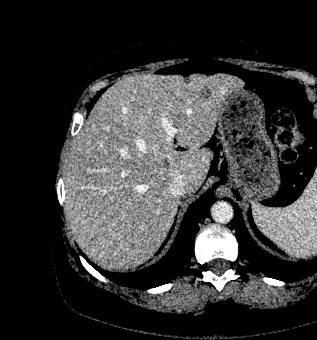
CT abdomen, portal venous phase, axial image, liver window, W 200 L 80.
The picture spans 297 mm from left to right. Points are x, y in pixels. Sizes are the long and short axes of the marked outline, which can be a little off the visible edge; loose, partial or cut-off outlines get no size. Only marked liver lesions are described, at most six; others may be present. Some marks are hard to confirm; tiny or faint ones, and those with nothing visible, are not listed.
This slice shows at least two marked liver lesions. (1) Round poorly enhancing, hypoattenuating focal lesion, 1.2 x 1.0 cm, in the left hepatic lobe, at (205, 93). (2) 0.8 x 0.6 cm hypoattenuating lesion in the liver, at (166, 163). Lesion 2 is too small to characterize. Lesion 1 is hypoattenuating to the liver parenchyma by about 35 HU (60 versus 95 HU).